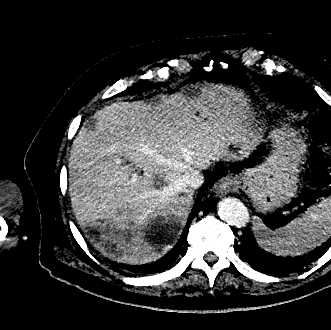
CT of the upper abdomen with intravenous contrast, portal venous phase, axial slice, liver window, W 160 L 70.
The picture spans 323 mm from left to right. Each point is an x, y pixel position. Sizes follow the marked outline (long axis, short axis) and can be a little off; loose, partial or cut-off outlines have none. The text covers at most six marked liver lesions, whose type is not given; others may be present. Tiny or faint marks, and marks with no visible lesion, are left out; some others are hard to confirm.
Description: Seven marked liver lesions are seen on this slice. (1) Lobulated hypoattenuating mass mostly in the right hepatic lobe, 96 by 38 mm overall, at (160, 231). (2) Hypoattenuating lesion in the left lobe, subcapsular, at (191, 91). It is larger on the slices below. (3) 15 by 14 mm rounded poorly enhancing, hypoattenuating lesion in the right hepatic lobe, at (158, 181). (4) Rounded hypoattenuating, poorly enhancing lesion, in the right hepatic lobe, at (91, 124). It is larger on the slices below. (5) 13 by 9 mm oval hypoattenuating focal lesion in the liver, subcapsular, at (155, 100). (6) 11 by 7 mm hypoattenuating lesion in the left liver lobe, at (233, 148). Lesion 1 measures about 40 HU against about 80 HU in the liver around it. It is partially enhancing, ranging from about 0 to 65 HU. It could be a cluster of lesions or two adjacent lesions that have merged.
Summary: Seven liver lesions in both lobes, the largest 9.6 cm on this slice. All are hypoattenuating to the liver.